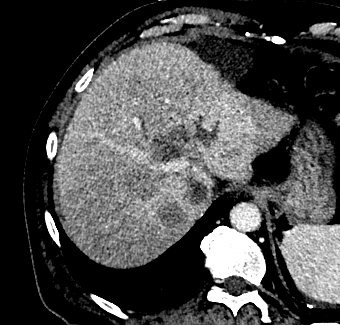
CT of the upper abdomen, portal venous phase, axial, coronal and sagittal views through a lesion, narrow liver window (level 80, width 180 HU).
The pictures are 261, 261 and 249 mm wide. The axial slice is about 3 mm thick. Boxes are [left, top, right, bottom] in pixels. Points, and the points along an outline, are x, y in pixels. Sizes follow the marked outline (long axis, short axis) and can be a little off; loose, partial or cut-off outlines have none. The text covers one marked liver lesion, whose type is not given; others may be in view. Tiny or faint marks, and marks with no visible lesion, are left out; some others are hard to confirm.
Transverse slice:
This slice shows a poorly enhancing, hypoattenuating focal lesion in the liver, about 23 by 18 mm. It measures about 45 HU against about 100 HU in the liver around it. Its bounding box is [185, 176, 208, 204].
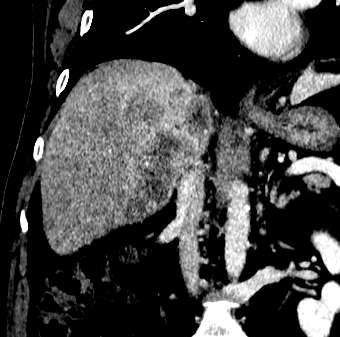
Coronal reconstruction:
28 by 18 mm. Position: [185, 99, 208, 134].
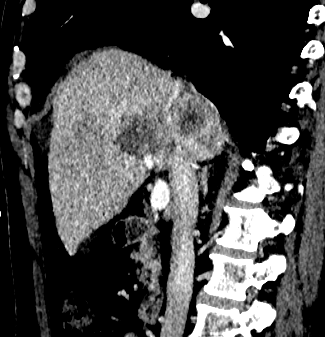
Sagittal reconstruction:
28 by 22 mm. Position: [178, 99, 204, 134].
Summary: The lesion spans 18 mm transverse, 22 mm anteroposterior and 28 mm craniocaudal, volume about 5.8 mL.